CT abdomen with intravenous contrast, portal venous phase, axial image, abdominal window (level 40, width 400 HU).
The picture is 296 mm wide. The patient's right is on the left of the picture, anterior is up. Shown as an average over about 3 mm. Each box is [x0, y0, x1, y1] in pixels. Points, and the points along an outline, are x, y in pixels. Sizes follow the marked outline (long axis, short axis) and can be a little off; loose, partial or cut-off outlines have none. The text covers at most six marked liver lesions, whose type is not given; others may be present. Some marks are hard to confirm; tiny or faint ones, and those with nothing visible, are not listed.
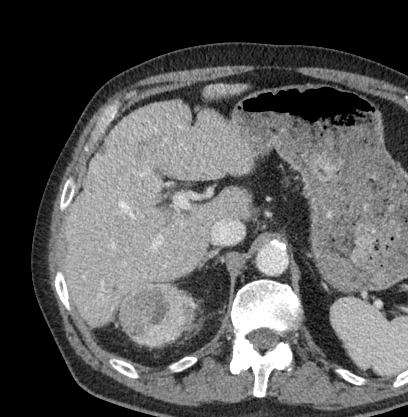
This slice shows a hypoattenuating lesion in the liver. It is larger on the slices below. It lies at (145, 145).